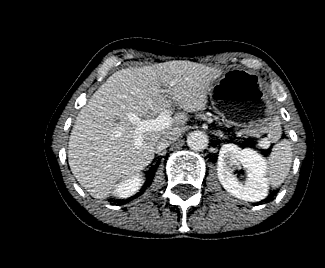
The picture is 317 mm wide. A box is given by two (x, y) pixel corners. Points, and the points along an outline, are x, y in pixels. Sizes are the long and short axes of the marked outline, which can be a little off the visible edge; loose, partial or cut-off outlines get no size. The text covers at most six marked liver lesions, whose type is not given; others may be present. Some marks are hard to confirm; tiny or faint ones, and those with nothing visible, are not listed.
Portal venous liver CT, axial slice, narrow liver window (level 80, width 180 HU).
On this image: This slice shows a hypoattenuating lesion in the right liver lobe, about 5 mm. At this size it is too small to characterize. Its bounding box is (115, 118)-(119, 122).
Summary: Hypoattenuating lesion in the right liver lobe, 5 mm on this slice.